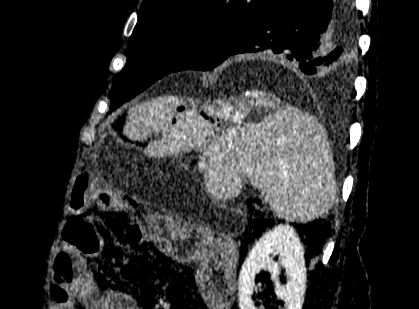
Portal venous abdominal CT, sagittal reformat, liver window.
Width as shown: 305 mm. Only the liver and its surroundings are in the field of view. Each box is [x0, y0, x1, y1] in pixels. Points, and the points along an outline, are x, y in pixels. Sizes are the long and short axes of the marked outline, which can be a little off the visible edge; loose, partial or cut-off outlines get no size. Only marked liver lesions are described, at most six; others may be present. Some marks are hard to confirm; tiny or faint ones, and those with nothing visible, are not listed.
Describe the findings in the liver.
This plane shows a hypoattenuating mass lesion in the right hepatic lobe.
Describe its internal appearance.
Its attenuation is about 70 HU; the adjacent liver is about 100 HU. It enhances only in part, measuring from about 30 to 110 HU.
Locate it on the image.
Location on the image: (255, 106).